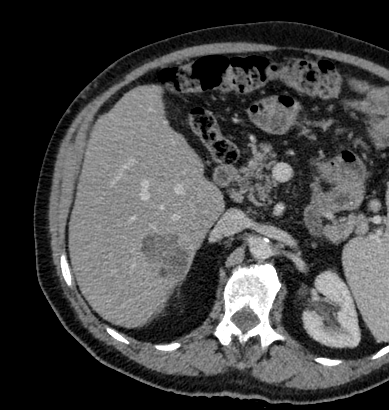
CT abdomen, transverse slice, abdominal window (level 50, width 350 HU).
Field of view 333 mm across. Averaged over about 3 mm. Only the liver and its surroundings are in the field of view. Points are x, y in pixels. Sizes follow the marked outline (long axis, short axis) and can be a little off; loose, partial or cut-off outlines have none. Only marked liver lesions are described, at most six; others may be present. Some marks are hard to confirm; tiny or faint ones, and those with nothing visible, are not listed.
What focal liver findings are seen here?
A hypoattenuating mass lesion is seen in the right lobe; it measures about 46 x 35 mm on this slice.
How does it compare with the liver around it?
It measures about 30 HU against about 70 HU in the liver around it.